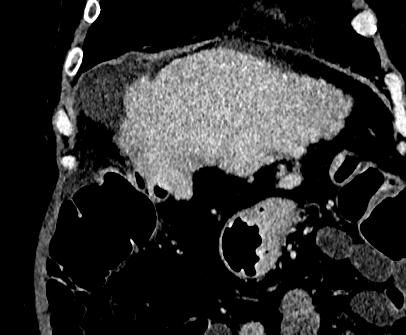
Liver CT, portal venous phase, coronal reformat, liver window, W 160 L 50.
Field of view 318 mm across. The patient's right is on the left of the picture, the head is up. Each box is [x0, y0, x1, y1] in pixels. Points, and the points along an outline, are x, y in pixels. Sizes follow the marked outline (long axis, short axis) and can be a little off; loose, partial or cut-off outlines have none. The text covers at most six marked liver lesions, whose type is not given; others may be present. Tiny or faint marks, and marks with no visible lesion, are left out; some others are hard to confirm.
This plane shows two marked liver lesions. (1) Lobulated mildly hypoattenuating focal lesion, in the liver, at (137, 152). This plane passes near its edge. (2) Slightly hypoattenuating focal lesion in the left liver lobe, subcapsular, at (195, 161). Lesion 1 measures about 55 HU against about 70 HU in the liver around it. Its outline is notched, as when neighboring lesions touch.